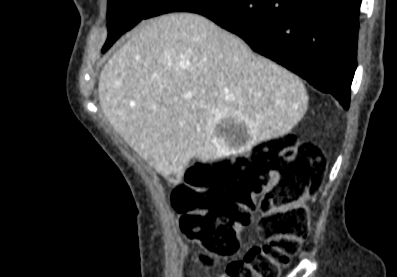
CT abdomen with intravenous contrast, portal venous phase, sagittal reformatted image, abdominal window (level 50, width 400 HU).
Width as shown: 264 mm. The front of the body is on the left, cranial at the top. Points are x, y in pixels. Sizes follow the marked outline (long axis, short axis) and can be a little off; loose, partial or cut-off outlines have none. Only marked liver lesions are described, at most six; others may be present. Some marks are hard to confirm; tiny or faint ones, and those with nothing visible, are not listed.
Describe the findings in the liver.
This plane shows two marked liver lesions. (1) Poorly enhancing, hypoattenuating focal lesion, 25 x 20 mm, in the right lobe, at (235, 134). (2) Hyperattenuating focal lesion, in the right liver lobe, at (180, 58). Only its margin lies in this plane.
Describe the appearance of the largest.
Lesion 1 is hypoattenuating to the liver parenchyma by about 80 HU (50 versus 130 HU).